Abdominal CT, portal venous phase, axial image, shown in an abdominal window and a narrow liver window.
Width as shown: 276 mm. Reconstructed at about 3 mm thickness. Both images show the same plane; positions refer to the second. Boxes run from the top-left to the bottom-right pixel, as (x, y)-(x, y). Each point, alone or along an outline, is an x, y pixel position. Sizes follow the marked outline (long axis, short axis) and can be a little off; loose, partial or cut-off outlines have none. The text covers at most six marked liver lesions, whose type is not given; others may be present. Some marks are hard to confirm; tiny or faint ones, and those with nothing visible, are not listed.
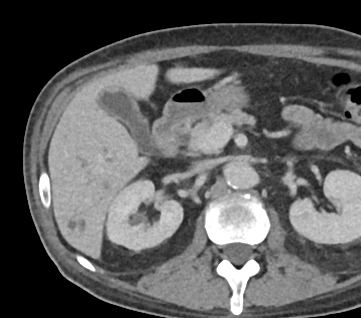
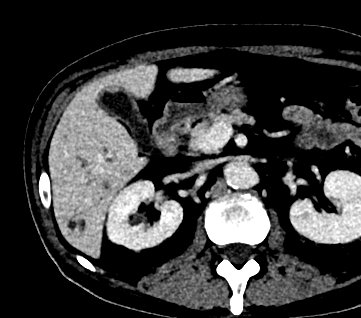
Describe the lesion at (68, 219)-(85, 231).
Oval poorly enhancing, hypoattenuating lesion in the right liver lobe, toward the back, about 14 by 10 mm. It is hypoattenuating to the liver parenchyma by about 55 HU (45 versus 100 HU). Its margin is well defined.
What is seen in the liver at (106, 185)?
Hypoattenuating lesion in the right lobe. It is larger on the slices above.